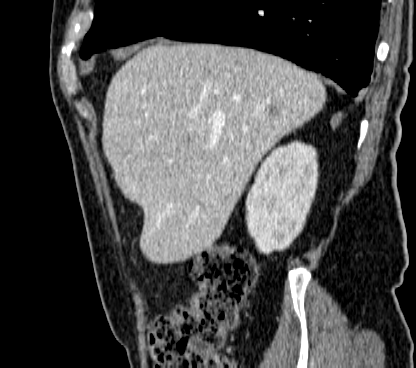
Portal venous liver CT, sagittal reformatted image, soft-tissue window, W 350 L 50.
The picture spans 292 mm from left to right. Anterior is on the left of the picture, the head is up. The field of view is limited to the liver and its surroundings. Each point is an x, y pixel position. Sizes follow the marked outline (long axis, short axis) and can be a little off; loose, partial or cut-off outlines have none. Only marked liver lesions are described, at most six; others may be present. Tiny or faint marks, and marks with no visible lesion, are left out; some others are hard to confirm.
{"findings": "Hypoattenuating lesion in the right liver lobe, about 9 x 7 mm. It is too small to characterize.", "position": "(273, 111).", "impression": "Hypoattenuating lesion in the right liver lobe, up to 9 mm here."}